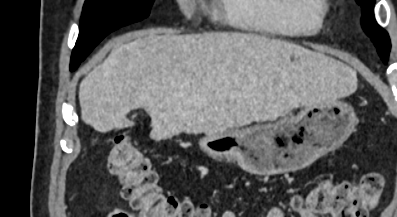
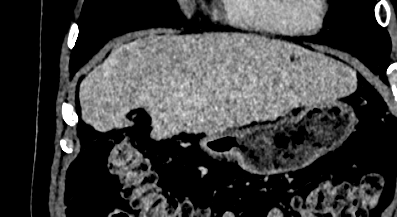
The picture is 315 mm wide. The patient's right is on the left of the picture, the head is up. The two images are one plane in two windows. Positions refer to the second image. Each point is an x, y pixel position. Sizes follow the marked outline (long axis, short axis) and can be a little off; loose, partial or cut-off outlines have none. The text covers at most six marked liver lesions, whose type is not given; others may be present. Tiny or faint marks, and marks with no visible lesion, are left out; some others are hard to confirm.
CT of the liver, coronal reformatted image, shown in an abdominal window and a narrow liver window.
FINDINGS: This plane shows a hypoattenuating lesion in the left liver lobe, about 0.8 cm. Location on the image: (293, 57).
Summary: Hypoattenuating lesion in the left liver lobe, up to 8 mm here.